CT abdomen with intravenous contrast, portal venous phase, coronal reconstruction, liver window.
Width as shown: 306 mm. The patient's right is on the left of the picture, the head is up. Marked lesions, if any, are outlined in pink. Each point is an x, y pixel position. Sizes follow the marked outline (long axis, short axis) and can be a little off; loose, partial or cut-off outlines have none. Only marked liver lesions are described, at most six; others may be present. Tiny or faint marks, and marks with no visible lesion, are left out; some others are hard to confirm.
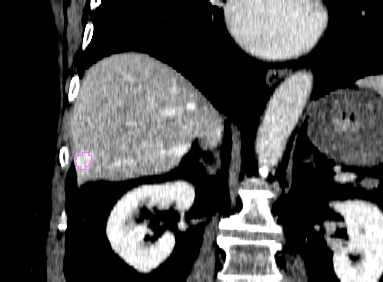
On this image: There is a hyperattenuating lesion in the right hepatic lobe, measuring about 14 by 11 mm. It is hyperattenuating to the liver parenchyma by about 35 HU (135 versus 100 HU).
IMPRESSION: Hyperattenuating lesion, 1.4 cm, in the right hepatic lobe.